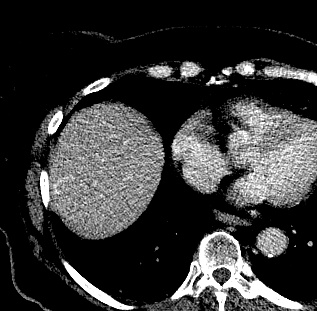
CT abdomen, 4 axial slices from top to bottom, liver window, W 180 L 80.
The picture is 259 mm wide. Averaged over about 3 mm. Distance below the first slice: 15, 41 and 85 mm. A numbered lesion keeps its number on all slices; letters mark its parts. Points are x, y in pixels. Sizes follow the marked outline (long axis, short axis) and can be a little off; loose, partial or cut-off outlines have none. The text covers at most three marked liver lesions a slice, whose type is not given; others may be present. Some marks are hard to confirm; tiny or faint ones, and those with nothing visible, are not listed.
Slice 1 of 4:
No focal liver lesion is marked on this slice. The liver measures about 85 HU.
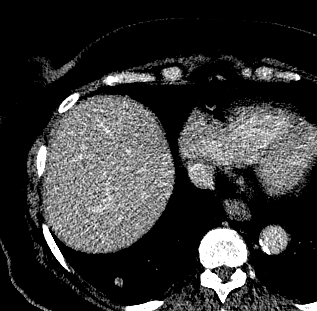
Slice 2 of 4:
No marked lesion here. The liver measures about 90 HU.
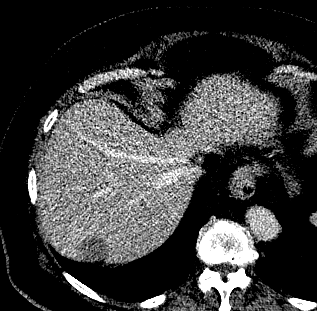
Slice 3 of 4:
(1) A rounded hypoattenuating focal lesion is seen in the right lobe, posteriorly, subcapsular; it measures about 24 by 23 mm on this slice. It measures about 55 HU against about 95 HU in the liver around it.
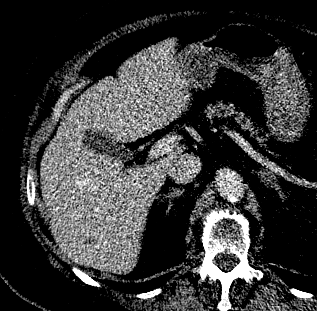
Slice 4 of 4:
(2) This slice shows an ovoid hypoattenuating focal lesion in the right liver lobe, toward the back, about 12 by 9 mm. Its attenuation is about 60 HU; the adjacent liver is about 90 HU. Position: (87, 239).
Summary: Two marked liver lesions are seen on these slices in the right lobe. The largest spans 28 mm transverse, 23 mm anteroposterior and 21 mm craniocaudal, volume about 5.3 mL.